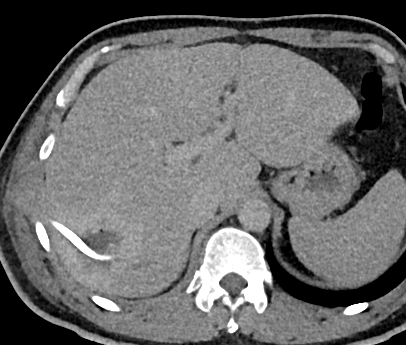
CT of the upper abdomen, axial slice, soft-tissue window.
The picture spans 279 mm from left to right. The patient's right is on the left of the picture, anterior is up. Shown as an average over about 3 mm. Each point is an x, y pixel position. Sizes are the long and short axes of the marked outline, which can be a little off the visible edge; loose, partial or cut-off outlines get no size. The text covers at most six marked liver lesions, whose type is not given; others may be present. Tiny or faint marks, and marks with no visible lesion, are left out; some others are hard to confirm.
On this image: Heterogeneous lesion in the right hepatic lobe, toward the back. A markedly hyperattenuating focus of over 1000 HU lies within it. Location on the image: (98, 246).
Conclusion: Heterogeneous lesion in the right hepatic lobe on this slice.